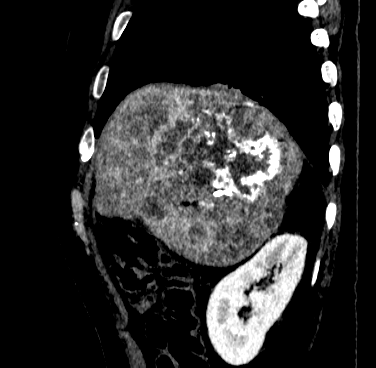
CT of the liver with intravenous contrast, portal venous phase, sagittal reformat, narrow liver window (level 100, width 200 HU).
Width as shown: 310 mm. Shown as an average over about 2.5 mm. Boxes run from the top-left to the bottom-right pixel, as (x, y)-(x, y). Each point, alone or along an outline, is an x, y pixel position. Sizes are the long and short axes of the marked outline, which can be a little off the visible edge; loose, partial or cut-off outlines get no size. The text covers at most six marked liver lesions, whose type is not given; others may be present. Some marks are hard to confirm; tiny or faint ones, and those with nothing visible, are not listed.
On this image: A large lobulated heterogeneous lesion is seen in the right hepatic lobe, abutting the liver capsule. It could be a cluster of lesions or two adjacent lesions that have merged. A markedly hyperattenuating focus of over 300 HU lies within it at (274, 158). Position: (228, 161).
IMPRESSION: Large lobulated heterogeneous lesion in the right hepatic lobe on this plane.